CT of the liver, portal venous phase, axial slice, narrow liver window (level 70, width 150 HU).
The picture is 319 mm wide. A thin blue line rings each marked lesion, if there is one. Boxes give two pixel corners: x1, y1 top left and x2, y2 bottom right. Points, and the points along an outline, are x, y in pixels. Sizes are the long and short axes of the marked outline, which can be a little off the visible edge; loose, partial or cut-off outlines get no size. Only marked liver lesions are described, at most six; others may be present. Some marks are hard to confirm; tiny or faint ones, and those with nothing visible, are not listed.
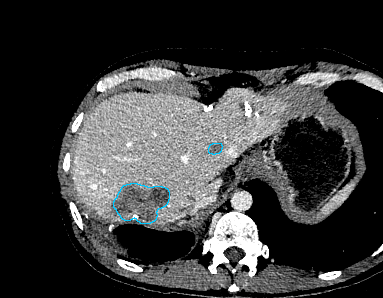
{"findings": "Two marked liver lesions are seen on this slice. (1) Hypoattenuating lesion, 4.7 x 3.4 cm, in the right hepatic lobe, toward the back, at (137, 201). (2) Ovoid poorly enhancing, hypoattenuating focal lesion, 1.1 x 0.8 cm, in the liver, at (215, 148).", "appearance": "Lesion 1 measures about 60 HU against about 90 HU in the liver around it. A markedly hyperattenuating focus of over 500 HU lies within it at (135, 216).", "impression": "Multiple liver lesions, up to 4.7 cm here."}